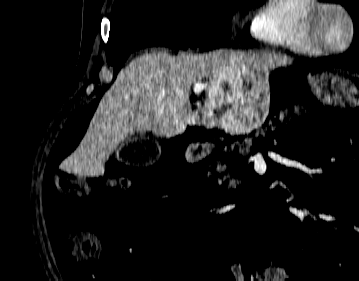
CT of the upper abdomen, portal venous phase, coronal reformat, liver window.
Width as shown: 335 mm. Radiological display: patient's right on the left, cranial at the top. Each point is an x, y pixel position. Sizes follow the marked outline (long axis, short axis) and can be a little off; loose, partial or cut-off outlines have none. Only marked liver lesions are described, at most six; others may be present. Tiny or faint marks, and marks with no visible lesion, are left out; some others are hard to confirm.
A lesion is seen in the left lobe. Position: (244, 96).